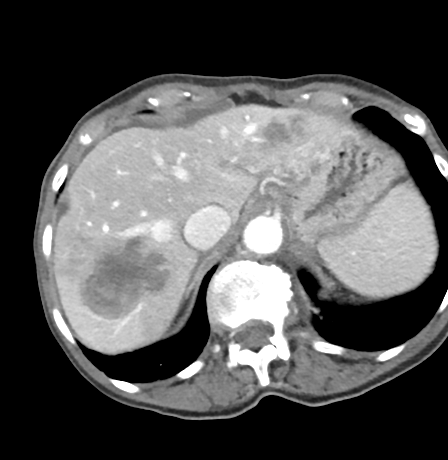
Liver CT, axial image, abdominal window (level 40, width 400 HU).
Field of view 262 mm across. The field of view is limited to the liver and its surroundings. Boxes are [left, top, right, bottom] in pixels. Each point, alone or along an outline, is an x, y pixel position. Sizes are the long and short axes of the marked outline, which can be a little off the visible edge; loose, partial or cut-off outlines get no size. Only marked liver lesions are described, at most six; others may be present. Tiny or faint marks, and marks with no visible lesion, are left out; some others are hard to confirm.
{"findings": "This slice shows two marked liver lesions. (1) 55 by 41 mm ovoid hypoattenuating mass in the right lobe, outline 133,237 143,239 152,250 160,253 165,258 170,271 170,278 160,291 147,293 127,314 120,317 107,317 98,314 83,302 81,296 82,280 88,273 95,255 103,246. (2) 28 by 17 mm oval hypoattenuating focal lesion in the left liver lobe, outline 296,115 300,116 302,119 302,130 299,135 290,142 279,147 268,148 263,144 263,140 260,136 260,129 262,127 273,119 286,120.", "appearance": "Lesion 1 measures about 60 HU against about 135 HU in the liver around it. Its attenuation is heterogeneous, from about 30 to 95 HU.", "impression": "Two liver lesions in both lobes, the largest 5.5 cm on this slice."}